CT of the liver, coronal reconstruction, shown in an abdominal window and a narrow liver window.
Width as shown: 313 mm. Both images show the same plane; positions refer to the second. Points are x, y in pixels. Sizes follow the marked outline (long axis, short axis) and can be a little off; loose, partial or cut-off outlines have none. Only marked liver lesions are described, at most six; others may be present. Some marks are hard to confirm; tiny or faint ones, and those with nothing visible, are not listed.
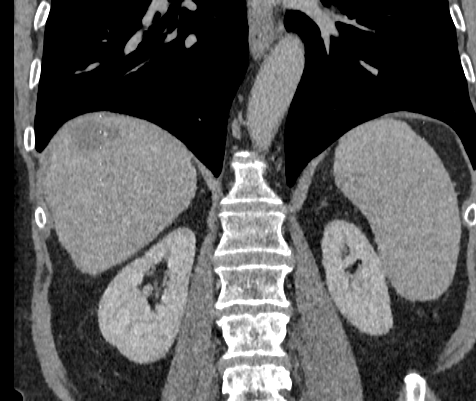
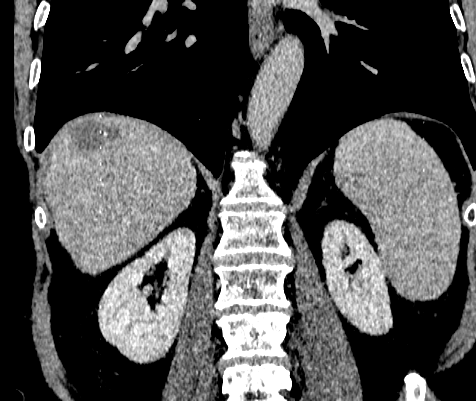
FINDINGS: An ovoid hypoattenuating mass lesion is seen in the right liver lobe; it measures about 32 x 22 mm on this plane. It measures about 55 HU against about 85 HU in the liver around it.
Conclusion: Ovoid hypoattenuating mass lesion in the right liver lobe, up to 3.2 cm here.